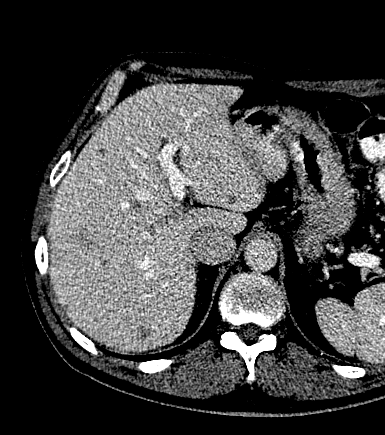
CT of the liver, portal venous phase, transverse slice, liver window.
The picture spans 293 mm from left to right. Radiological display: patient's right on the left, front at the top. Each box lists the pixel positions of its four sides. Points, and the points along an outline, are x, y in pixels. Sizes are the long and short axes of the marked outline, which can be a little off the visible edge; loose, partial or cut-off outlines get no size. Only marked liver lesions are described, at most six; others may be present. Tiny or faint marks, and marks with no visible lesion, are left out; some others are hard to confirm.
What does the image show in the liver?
This slice shows at least three marked liver lesions. (1) 10 x 10 mm round hypoattenuating lesion in the right lobe, toward the back, outline (142, 326) (150, 329) (150, 334) (145, 338) (142, 338) (139, 335) (139, 328). (2) 6 mm hypoattenuating lesion in the left hepatic lobe, within left=229, top=196, right=235, bottom=202. (3) Hypoattenuating lesion, 5 mm, in the right lobe, toward the front, within left=99, top=149, right=104, bottom=154. At this size, lesions 2 and 3 are too small to characterize.
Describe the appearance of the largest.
Lesion 1's attenuation is about 75 HU; the adjacent liver is about 110 HU.